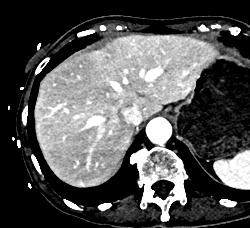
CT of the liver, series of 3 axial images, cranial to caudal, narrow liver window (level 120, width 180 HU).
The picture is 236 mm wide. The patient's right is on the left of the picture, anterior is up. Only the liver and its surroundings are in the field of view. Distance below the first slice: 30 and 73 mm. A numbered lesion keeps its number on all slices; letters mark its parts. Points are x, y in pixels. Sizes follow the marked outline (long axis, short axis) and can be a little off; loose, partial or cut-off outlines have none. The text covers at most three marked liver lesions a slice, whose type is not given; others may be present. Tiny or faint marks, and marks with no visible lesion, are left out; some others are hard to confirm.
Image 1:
No focal liver lesion is marked on this slice.
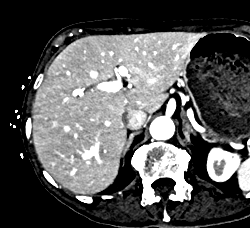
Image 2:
No marked lesion here.
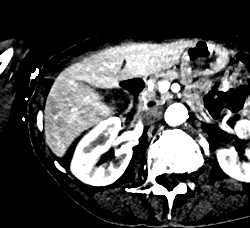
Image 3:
(1) Hypoattenuating focal lesion in the right lobe. Location on the image: (54, 110).
Summary: One liver lesion is marked in the scan in the right lobe.